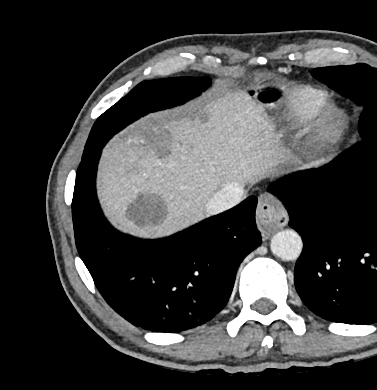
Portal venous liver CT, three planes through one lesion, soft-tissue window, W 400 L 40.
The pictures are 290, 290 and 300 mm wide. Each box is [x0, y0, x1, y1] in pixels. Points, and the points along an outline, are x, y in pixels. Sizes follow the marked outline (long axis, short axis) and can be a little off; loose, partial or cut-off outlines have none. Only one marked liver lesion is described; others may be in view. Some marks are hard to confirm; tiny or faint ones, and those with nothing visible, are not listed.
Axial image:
Hypoattenuating lesion in the right hepatic lobe, about 3.3 x 2.6 cm. Its attenuation is about 40 HU; the adjacent liver is about 110 HU. It is well circumscribed. Its outline runs through 142,193 158,194 166,203 167,215 161,223 157,225 140,226 135,224 127,217 126,210 129,204 139,194.
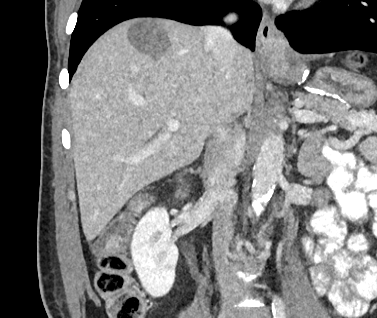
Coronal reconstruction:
3.6 x 2.9 cm. Its edge follows 143,19 153,19 162,23 169,39 169,48 165,54 159,57 150,57 146,54 139,52 129,42 128,29 130,25 137,20.
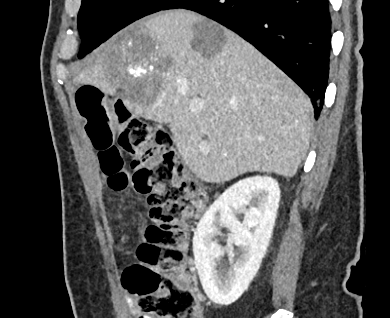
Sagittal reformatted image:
3.1 x 2.8 cm. Outline: 201,19 207,19 216,23 224,30 225,33 225,40 221,49 212,57 202,56 198,51 194,50 191,45 191,41 193,38 193,25 195,22.
Impression: The lesion spans 34 mm transverse, 28 mm anteroposterior and 30 mm craniocaudal, volume about 13 mL.